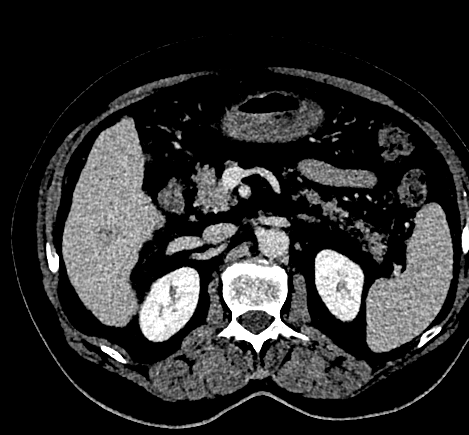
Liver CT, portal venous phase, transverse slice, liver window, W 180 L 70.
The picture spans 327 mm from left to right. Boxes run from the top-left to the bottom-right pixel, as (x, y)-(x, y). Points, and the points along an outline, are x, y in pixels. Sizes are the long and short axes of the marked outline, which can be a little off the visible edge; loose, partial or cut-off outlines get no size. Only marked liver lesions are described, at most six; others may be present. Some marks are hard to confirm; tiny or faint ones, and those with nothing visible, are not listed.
{"findings": "This slice shows a round hypoattenuating lesion in the right liver lobe, about 13 by 12 mm.", "appearance": "It is hypoattenuating to the liver parenchyma by about 20 HU (75 versus 95 HU).", "position": "Its edge follows (102, 228) (111, 229) (115, 234) (108, 244) (103, 244) (98, 239) (98, 231).", "impression": "Round hypoattenuating lesion, 1.3 cm, in the right liver lobe."}